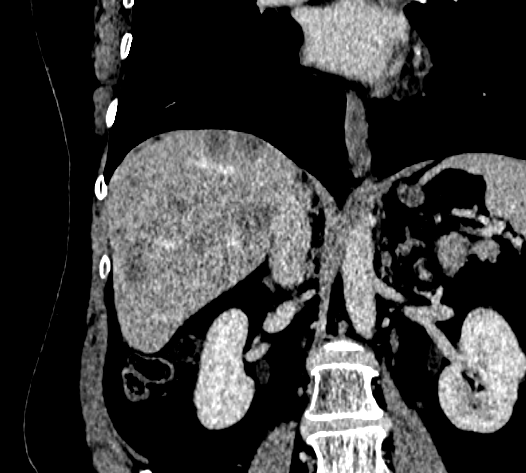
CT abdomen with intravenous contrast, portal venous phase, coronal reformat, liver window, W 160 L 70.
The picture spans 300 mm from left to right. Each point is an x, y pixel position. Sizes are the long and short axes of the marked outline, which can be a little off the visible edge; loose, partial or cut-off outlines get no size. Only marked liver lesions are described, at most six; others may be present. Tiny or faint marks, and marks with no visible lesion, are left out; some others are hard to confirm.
Four marked liver lesions are seen on this plane. (1) 25 x 21 mm round hypoattenuating focal lesion in the right lobe, at (254, 220). (2) Lobulated poorly enhancing, hypoattenuating mass lesion in the right hepatic lobe, 34 x 14 mm overall, at (217, 143). (3) Hypoattenuating focal lesion, in the right lobe, at (135, 265). (4) Hypoattenuating lesion in the right liver lobe, at (201, 244). Only its margin lies in this plane. Lesion 1 measures about 60 HU against about 85 HU in the liver around it.